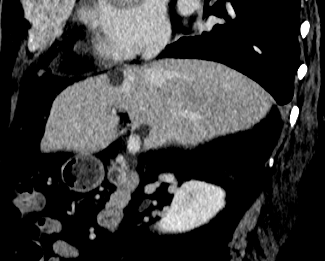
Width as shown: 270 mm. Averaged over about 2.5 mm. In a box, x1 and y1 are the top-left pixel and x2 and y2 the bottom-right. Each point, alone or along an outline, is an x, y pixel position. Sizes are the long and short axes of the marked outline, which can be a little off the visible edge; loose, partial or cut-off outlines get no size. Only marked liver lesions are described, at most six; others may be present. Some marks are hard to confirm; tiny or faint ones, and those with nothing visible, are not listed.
CT of the upper abdomen, sagittal reformat, narrow liver window (level 70, width 200 HU).
Findings: Two focal liver lesions are marked on this plane. (1) Round hypoattenuating lesion, 16 by 14 mm, in the liver, within x1=108 y1=69 x2=123 y2=86. (2) Hypoattenuating lesion, 11 by 10 mm, in the liver, within x1=138 y1=124 x2=150 y2=136. Lesion 1's attenuation is about 15 HU; the adjacent liver is about 85 HU. Its margin is well defined.
Conclusion: Multiple liver lesions, up to 1.6 cm here.